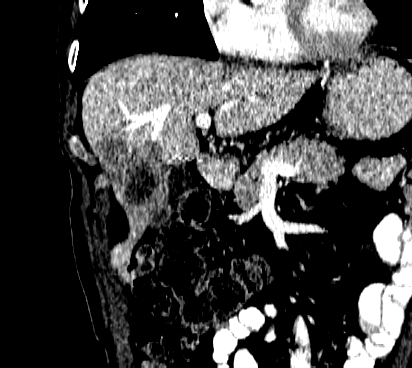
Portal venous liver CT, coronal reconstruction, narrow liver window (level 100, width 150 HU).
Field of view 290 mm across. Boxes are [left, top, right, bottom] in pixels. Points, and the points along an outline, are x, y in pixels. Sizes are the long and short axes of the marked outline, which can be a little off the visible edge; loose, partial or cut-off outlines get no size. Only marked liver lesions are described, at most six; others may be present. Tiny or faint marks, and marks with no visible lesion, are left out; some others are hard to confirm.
- Findings: Hypoattenuating mass in the right hepatic lobe, about 57 by 38 mm.
- Appearance: Its attenuation is about 70 HU; the adjacent liver is about 115 HU. It enhances only in part, measuring from about 25 to 105 HU.
- Position: Its edge follows 105,135 117,135 118,138 125,140 125,142 131,147 156,145 160,150 160,168 163,174 163,178 157,190 155,191 151,202 148,202 147,205 126,205 125,202 122,202 118,195 116,181 103,161 101,140 105,137.
- Impression: Hypoattenuating mass in the right hepatic lobe, up to 5.7 cm here.